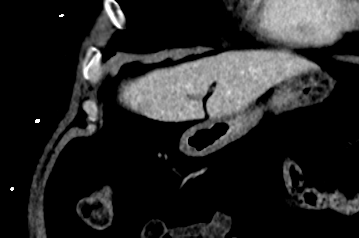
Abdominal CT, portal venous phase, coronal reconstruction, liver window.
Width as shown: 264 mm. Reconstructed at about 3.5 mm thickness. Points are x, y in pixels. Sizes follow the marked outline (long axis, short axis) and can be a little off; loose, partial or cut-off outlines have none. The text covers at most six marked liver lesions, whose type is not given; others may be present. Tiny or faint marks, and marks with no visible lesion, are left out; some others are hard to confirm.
- Findings: This plane shows a hypoattenuating focal lesion in the left hepatic lobe.
- Position: (189, 96).
- Impression: Hypoattenuating focal lesion in the left hepatic lobe.